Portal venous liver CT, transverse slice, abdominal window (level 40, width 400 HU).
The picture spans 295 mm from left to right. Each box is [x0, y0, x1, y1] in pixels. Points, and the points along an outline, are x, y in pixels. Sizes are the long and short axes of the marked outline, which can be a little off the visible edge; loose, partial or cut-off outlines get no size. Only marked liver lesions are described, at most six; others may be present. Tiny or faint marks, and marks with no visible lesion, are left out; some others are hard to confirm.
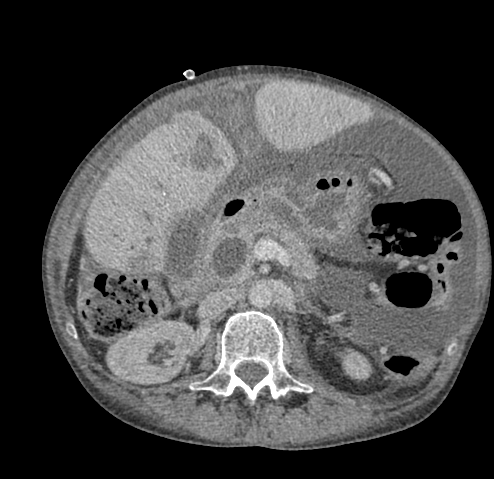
Two focal liver lesions are marked on this slice. (1) Hypoattenuating focal lesion, mainly in the left lobe, at (202, 155). This slice passes near its lower end. (2) Hypoattenuating lesion in the right hepatic lobe, at (143, 262). Lesion 1 is hypoattenuating to the liver parenchyma by about 45 HU (55 versus 100 HU). It enhances only in part, measuring from about 25 to 90 HU.